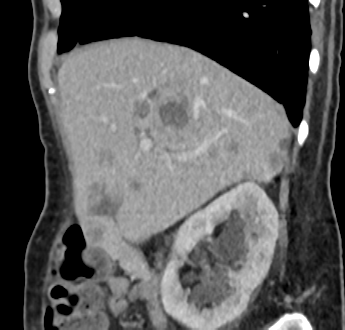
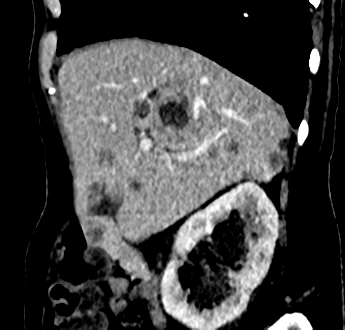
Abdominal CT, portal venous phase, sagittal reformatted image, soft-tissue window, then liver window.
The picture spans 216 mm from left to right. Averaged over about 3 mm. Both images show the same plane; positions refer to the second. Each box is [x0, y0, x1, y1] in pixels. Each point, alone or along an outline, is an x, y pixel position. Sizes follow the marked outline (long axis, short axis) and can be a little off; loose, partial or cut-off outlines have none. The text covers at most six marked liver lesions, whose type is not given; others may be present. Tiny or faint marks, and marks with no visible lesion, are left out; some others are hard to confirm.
FINDINGS: There are at least nine marked areas on this plane; they are parts of at least seven liver lesions. (1a) Hypoattenuating part, mainly in the right lobe, at (173, 109). (2) Hypoattenuating focal lesion, 15 by 12 mm, in the liver, abutting the liver capsule, within [86, 222, 103, 244]. (1b) Round poorly enhancing, hypoattenuating part, 12 by 11 mm, in the liver, within [134, 101, 149, 117]. (3) Oval hypoattenuating lesion, 10 by 8 mm, in the liver, within [98, 150, 113, 162]. (4a) Hypoattenuating part, 9 mm, in the right liver lobe, toward the back, within [269, 154, 281, 167]. (5) 8 by 6 mm hypoattenuating lesion in the liver, within [130, 181, 140, 189]. Part 1a's attenuation is about 45 HU; the adjacent liver is about 100 HU. It is partially enhancing, ranging from about 25 to 90 HU.
Summary: Multiple liver lesions. All are hypoattenuating to the liver.